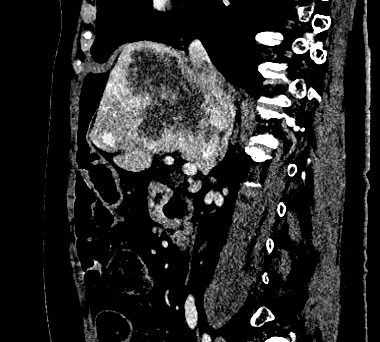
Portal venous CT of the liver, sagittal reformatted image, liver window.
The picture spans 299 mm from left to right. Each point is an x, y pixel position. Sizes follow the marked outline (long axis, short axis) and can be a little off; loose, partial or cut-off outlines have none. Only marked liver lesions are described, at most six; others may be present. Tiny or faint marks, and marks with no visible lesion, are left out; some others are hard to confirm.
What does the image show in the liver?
A large lobulated hypoattenuating lesion is seen in the liver, subcapsular.
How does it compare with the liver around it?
Its attenuation is about 55 HU; the adjacent liver is about 110 HU. It enhances only in part, measuring from about 20 to 125 HU. Its outline is notched, as when neighboring lesions touch.
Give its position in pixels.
Position: (171, 98).